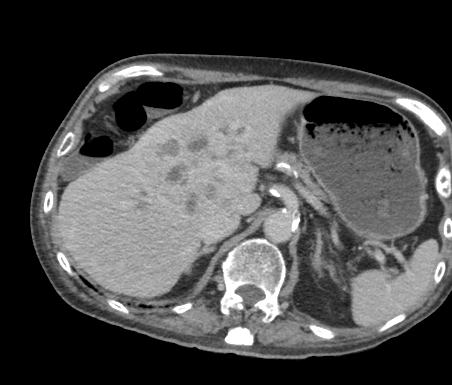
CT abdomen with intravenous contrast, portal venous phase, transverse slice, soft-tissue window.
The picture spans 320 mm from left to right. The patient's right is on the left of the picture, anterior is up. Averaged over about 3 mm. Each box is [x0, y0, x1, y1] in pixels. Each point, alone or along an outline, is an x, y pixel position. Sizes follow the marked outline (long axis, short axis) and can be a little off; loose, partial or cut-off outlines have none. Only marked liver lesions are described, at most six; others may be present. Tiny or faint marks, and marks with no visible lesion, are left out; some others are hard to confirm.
Large lobulated mass lesion with heterogeneous contrast enhancement in the liver. It ranges from about 40 to 120 HU. It could be a cluster of lesions or two adjacent lesions that have merged. It lies at (202, 164).